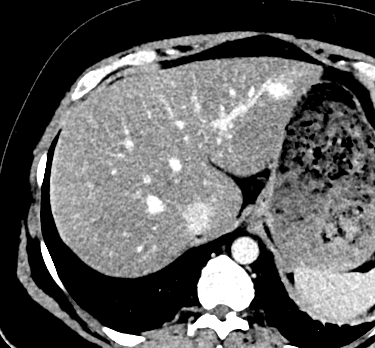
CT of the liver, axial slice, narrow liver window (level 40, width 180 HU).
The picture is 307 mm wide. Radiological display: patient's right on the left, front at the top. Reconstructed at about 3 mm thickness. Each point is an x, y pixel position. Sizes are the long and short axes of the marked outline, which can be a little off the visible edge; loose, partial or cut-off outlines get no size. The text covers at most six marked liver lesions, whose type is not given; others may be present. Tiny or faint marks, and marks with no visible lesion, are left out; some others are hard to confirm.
On this image: An oval hyperattenuating lesion is seen in the left hepatic lobe; it measures about 1.9 x 1.3 cm on this slice. Its attenuation is about 135 HU; the adjacent liver is about 60 HU.
IMPRESSION: Oval hyperattenuating lesion, 1.9 cm, in the left hepatic lobe.